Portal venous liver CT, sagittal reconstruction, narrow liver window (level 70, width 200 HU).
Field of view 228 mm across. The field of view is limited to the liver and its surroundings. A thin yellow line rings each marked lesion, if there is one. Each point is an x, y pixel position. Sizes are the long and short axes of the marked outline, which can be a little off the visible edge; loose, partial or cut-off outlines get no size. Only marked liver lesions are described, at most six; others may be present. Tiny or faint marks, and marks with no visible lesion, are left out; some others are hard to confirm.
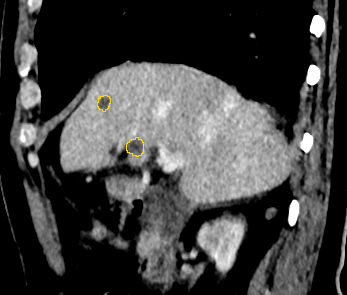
FINDINGS: Two marked liver lesions are seen on this plane. (1) Hypoattenuating lesion, 1.1 x 1.1 cm, in the right lobe, at (135, 146). (2) Ovoid hypoattenuating lesion, 1.0 x 0.7 cm, in the liver, at (104, 102). Lesion 1 measures about 35 HU against about 100 HU in the liver around it.
IMPRESSION: Two liver lesions, the largest 1.1 cm on this plane.